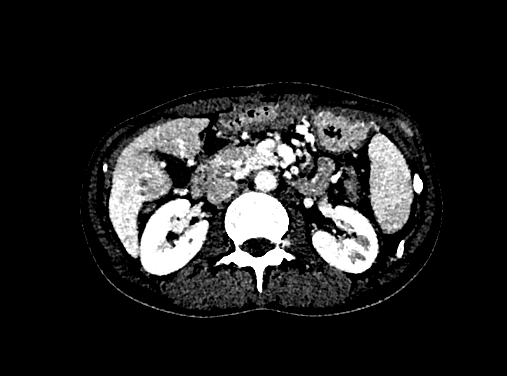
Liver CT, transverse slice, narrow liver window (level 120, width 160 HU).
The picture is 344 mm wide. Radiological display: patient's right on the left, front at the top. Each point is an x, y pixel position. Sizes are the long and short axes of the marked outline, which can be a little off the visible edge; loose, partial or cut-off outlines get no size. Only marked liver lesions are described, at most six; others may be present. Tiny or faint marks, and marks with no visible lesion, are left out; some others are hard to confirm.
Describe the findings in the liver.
Hypoattenuating focal lesion in the right liver lobe. It is larger on the slices above.
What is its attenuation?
Its attenuation is about 135 HU; the adjacent liver is about 155 HU.
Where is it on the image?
Position: (149, 187).